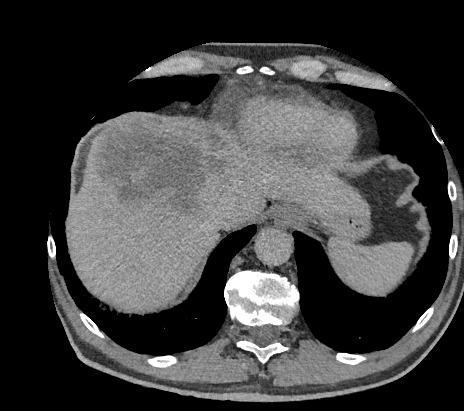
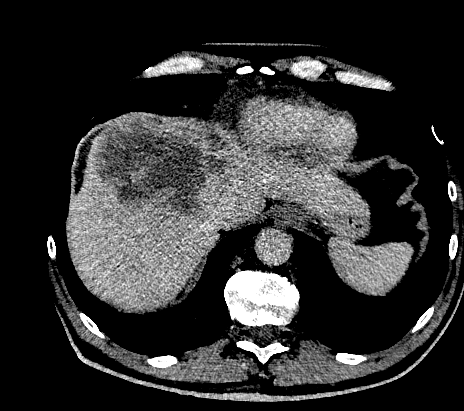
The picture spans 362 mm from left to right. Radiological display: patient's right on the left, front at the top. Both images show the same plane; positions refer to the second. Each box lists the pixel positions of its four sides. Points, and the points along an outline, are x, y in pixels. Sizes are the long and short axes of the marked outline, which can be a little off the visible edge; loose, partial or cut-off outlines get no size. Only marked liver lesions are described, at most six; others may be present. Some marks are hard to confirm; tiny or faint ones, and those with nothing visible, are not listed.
CT of the upper abdomen, axial slice, soft-tissue window, then liver window.
Large hypoattenuating mass mostly in the right hepatic lobe. Its attenuation is about 45 HU; the adjacent liver is about 75 HU. Location on the image: (149, 163).